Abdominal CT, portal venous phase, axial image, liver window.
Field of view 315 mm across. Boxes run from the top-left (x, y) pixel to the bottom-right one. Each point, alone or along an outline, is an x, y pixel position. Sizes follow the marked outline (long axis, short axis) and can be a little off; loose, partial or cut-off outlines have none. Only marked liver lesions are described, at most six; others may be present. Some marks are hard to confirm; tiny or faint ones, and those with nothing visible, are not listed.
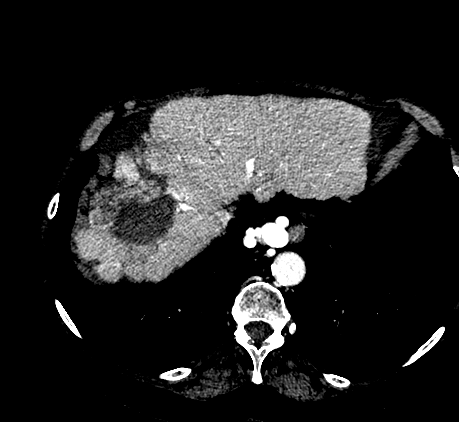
{"findings": "There is a poorly enhancing, hypoattenuating mass in the right lobe.", "appearance": "It measures about 55 HU against about 110 HU in the liver around it.", "position": "(137, 221).", "impression": "Poorly enhancing, hypoattenuating mass in the right lobe."}